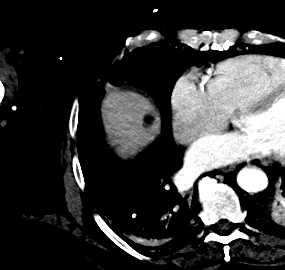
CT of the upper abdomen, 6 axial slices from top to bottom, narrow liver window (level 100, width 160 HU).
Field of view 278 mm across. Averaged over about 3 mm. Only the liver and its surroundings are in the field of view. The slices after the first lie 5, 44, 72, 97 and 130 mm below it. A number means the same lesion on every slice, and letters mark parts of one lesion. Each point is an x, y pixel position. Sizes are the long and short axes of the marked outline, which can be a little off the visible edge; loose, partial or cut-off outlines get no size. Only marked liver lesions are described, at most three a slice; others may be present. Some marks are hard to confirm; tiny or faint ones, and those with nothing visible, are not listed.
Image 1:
(1) There is a hypoattenuating focal lesion in the right liver lobe, measuring about 15 by 12 mm. It is hypoattenuating to the liver parenchyma by about 85 HU (15 versus 100 HU).
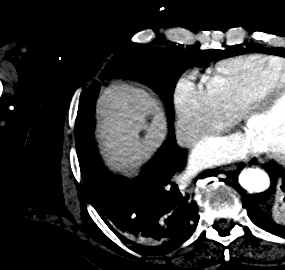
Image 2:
This slice shows two marked liver lesions. (2) 8 mm hypoattenuating lesion in the right liver lobe, at (142, 133). (1) Hypoattenuating lesion in the right hepatic lobe, at (149, 119). This slice passes near its lower end. Lesion 2 is too small to characterize.
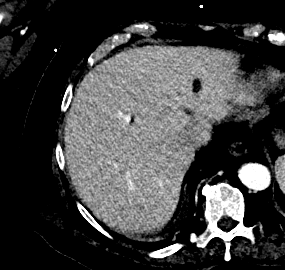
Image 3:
(3) There is an ovoid hypoattenuating lesion in the left hepatic lobe, measuring about 14 by 10 mm. It measures about 20 HU against about 115 HU in the liver around it. Its margin is well defined. It lies at (196, 85).
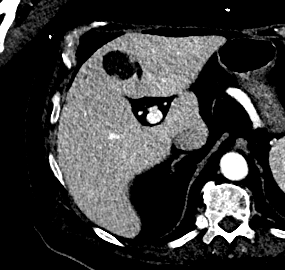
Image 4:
(4) An ovoid hypoattenuating focal lesion is seen mostly in the right hepatic lobe; it measures about 34 by 25 mm on this slice. It is well defined.
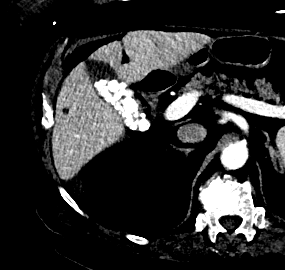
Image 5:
(5) This slice shows a hypoattenuating focal lesion in the right liver lobe, about 7 mm. At this size it is too small to characterize. Position: (65, 110).
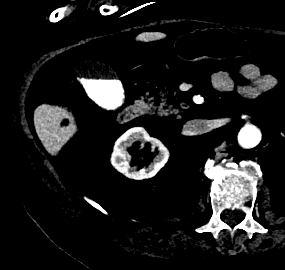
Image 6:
(6) Hypoattenuating lesion in the right hepatic lobe, about 10 by 8 mm. It is well defined. It lies at (65, 122).
Summary: These slices show six marked liver lesions in both lobes. The largest spans 31 mm transverse, 28 mm anteroposterior and 34 mm craniocaudal, volume about 12 mL.